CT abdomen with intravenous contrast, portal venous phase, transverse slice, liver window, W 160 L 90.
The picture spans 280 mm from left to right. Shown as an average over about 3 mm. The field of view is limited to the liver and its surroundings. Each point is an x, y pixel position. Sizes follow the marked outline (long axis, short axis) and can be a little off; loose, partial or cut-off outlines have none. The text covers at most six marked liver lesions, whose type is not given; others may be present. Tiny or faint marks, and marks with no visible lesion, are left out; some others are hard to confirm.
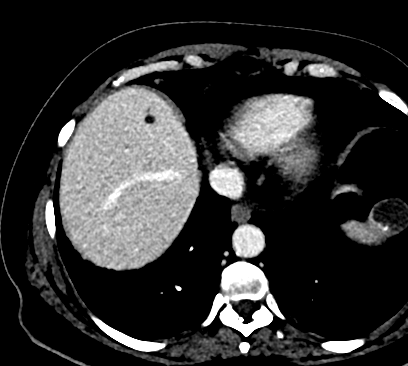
FINDINGS: A hypoattenuating lesion is seen in the liver; it measures about 7 mm on this slice. At this size it is too small to characterize. It lies at (150, 119).
Conclusion: Hypoattenuating lesion, 7 mm, in the liver.